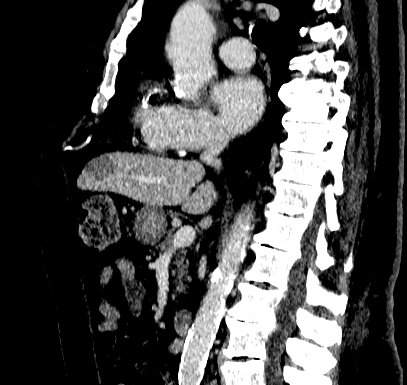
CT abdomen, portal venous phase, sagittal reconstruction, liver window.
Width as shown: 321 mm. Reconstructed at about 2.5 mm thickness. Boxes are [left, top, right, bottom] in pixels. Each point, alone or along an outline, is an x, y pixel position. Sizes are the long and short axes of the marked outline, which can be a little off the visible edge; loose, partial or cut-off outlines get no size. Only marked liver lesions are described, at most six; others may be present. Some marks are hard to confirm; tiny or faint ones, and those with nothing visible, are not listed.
This plane shows a poorly enhancing, hypoattenuating lesion in the left liver lobe, abutting the liver capsule, about 24 x 18 mm. It measures about 60 HU against about 95 HU in the liver around it. Its edge follows 101,156 107,156 110,158 114,165 113,173 102,180 93,180 89,178 85,170 89,163.